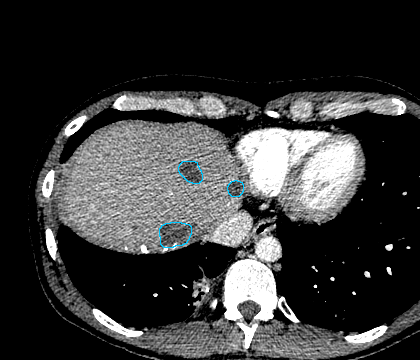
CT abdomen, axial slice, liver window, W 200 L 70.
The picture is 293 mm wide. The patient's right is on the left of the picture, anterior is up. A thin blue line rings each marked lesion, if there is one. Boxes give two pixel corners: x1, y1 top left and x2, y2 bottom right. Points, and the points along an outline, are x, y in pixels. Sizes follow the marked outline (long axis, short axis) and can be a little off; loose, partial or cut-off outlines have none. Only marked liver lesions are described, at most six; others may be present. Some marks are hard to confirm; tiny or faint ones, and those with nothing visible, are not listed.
Description: Three focal liver lesions are marked on this slice. (1) Oval hypoattenuating lesion, 23 x 17 mm, in the right liver lobe, toward the back, at (172, 234). (2) Oval hypoattenuating lesion, 18 x 13 mm, in the liver, at (190, 170). (3) 11 x 10 mm hypoattenuating focal lesion in the liver, at (235, 188). Lesion 1 measures about 40 HU against about 80 HU in the liver around it.
Summary: Multiple liver lesions, up to 2.3 cm here. All are hypoattenuating to the liver.